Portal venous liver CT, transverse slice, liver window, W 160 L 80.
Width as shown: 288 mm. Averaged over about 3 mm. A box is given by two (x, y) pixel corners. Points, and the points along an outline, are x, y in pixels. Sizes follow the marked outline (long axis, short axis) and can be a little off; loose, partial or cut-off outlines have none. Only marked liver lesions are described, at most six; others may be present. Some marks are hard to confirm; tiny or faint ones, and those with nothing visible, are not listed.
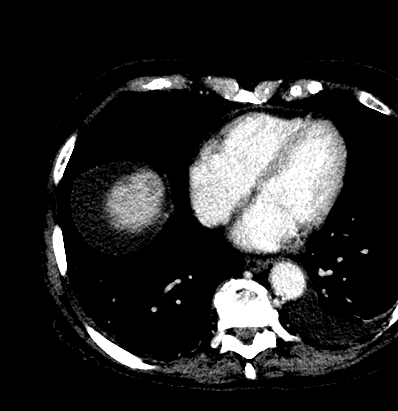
This slice shows a rounded hypoattenuating lesion in the liver, about 10 by 9 mm. It is hypoattenuating to the liver parenchyma by about 20 HU (80 versus 100 HU). Its outline runs through (149, 179) (155, 179) (157, 181) (158, 186) (155, 190) (151, 191) (147, 187) (146, 183).